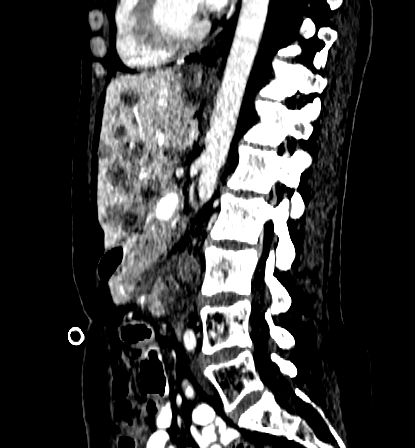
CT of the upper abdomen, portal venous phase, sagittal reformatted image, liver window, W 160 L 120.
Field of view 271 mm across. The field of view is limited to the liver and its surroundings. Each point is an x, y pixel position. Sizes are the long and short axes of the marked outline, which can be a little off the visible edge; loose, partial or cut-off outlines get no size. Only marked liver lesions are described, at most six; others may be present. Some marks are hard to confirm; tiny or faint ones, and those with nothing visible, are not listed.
FINDINGS: This plane shows three marked areas, which belong to two liver lesions. (1a) Large hypoattenuating part in the liver, at (134, 172). (2) Hypoattenuating focal lesion, 2.6 x 1.1 cm, in the liver, at (190, 94). (1b) Hypoattenuating part, 2.1 x 1.2 cm, in the left liver lobe, at (128, 98). Part 1a is hypoattenuating to the liver parenchyma by about 35 HU (110 versus 145 HU). It shows heterogeneous contrast enhancement, from about 65 to 155 HU. Its outline is notched, as when neighboring lesions touch.
Impression: Multiple liver lesions. All are hypoattenuating to the liver.